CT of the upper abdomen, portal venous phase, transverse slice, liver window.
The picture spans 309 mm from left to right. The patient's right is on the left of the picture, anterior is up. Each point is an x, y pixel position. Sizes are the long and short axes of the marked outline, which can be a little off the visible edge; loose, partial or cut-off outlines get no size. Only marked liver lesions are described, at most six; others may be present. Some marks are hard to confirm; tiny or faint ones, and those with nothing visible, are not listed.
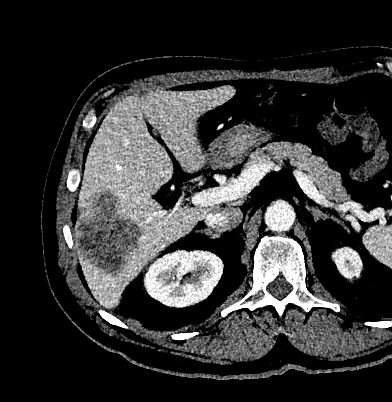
Poorly enhancing, hypoattenuating mass lesion in the right liver lobe, about 66 x 52 mm. It is hypoattenuating to the liver parenchyma by about 60 HU (50 versus 110 HU).